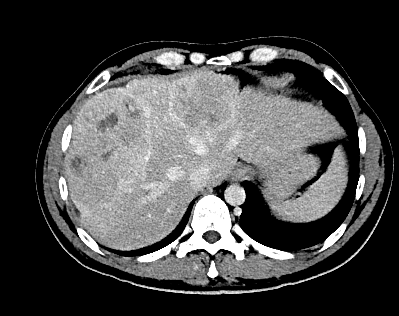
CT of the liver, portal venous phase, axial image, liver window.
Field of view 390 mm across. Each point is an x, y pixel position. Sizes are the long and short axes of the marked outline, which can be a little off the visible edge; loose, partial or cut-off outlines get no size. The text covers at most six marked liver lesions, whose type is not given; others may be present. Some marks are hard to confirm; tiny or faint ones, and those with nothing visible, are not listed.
On this image: Two focal liver lesions are marked on this slice. (1) 122 by 71 mm almost isoattenuating mass mostly in the right hepatic lobe, at (105, 162). (2) 67 by 58 mm round slightly hypoattenuating mass lesion mainly in the left lobe, at (202, 102).
Impression: Two liver lesions in both lobes, the largest 12.2 cm on this slice.